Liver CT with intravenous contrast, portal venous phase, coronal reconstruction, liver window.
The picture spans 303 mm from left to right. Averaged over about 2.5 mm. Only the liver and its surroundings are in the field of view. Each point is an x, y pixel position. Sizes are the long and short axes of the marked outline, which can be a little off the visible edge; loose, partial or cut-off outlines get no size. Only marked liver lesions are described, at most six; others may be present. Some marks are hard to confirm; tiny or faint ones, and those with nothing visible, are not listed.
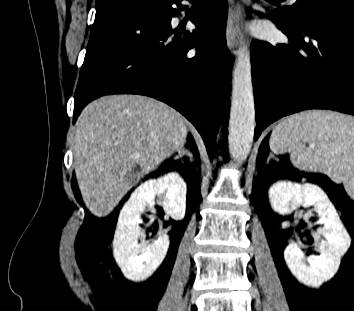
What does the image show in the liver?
An ovoid poorly enhancing, hypoattenuating lesion is seen in the right hepatic lobe; it measures about 1.8 x 1.1 cm on this plane.
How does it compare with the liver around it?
It measures about 45 HU against about 75 HU in the liver around it.